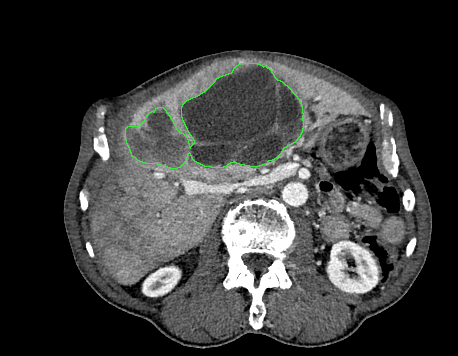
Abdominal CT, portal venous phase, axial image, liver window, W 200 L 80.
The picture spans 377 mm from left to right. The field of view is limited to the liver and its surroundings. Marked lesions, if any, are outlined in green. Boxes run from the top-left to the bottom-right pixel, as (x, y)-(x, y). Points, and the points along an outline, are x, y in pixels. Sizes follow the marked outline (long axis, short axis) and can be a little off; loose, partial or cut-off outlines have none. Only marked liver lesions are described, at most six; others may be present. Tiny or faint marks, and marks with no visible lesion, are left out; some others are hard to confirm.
Findings: Hypoattenuating, poorly enhancing mass in the liver, about 147 x 84 mm. It measures about 35 HU against about 90 HU in the liver around it.
Conclusion: Hypoattenuating, poorly enhancing mass, 14.7 cm, in the liver.